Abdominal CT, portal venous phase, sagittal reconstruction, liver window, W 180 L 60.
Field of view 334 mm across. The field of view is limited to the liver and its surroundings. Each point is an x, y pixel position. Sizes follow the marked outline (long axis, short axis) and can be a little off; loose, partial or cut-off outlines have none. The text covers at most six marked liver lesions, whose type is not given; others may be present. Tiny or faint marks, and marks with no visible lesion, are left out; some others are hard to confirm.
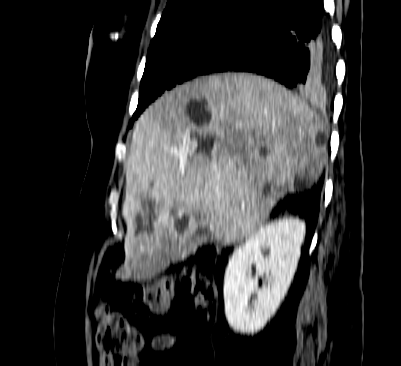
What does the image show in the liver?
This plane shows at least six marked areas, which belong to at least four liver lesions. (1a) Large hypoattenuating part in the right liver lobe, at (248, 146). (2) Hypoattenuating mass in the right liver lobe, at (192, 224). (3) Oval hypoattenuating mass lesion in the liver, at (145, 217). Only its margin lies in this plane. (1b) Hypoattenuating part in the right lobe, toward the back, subcapsular, at (300, 182). (1c) Mildly hypoattenuating part, in the right lobe, toward the back, at (292, 123). (4) 12 x 10 mm round hypoattenuating lesion in the right hepatic lobe, posteriorly, at (321, 138).
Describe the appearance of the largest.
Part 1a measures about 50 HU against about 75 HU in the liver around it. It is partially enhancing, ranging from about 5 to 70 HU. Its outline is notched, as when neighboring lesions touch.